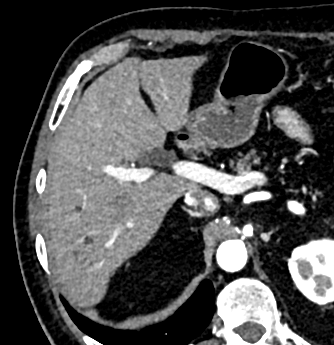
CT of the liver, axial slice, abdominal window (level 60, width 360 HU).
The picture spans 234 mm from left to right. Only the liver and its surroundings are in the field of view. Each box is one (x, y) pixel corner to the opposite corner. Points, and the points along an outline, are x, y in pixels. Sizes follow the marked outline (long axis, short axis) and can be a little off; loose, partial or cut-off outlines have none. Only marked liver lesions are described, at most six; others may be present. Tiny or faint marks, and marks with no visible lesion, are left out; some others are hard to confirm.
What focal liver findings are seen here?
Three focal liver lesions are marked on this slice. (1) 6 mm hypoattenuating focal lesion in the right lobe, posteriorly, within (84, 236) to (92, 243). (2) Hypoattenuating focal lesion in the right liver lobe, posteriorly, at (76, 254). It is larger on the slices above. (3) Hypoattenuating focal lesion, 4 mm, in the right liver lobe, within (76, 206) to (81, 210). At this size, lesions 1 and 3 are too small to characterize.